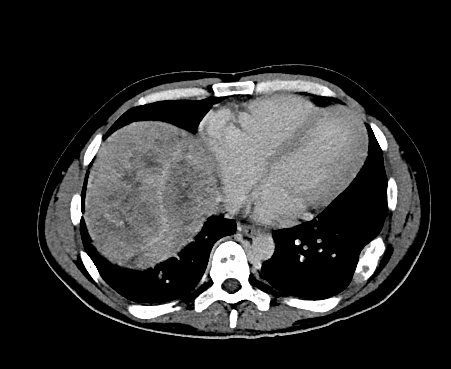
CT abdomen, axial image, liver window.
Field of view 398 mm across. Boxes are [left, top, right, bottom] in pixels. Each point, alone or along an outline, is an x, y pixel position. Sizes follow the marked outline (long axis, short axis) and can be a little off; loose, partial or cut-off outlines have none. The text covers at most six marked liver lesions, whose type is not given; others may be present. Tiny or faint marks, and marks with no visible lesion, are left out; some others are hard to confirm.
There is a large heterogeneous lesion mostly in the right hepatic lobe, abutting the liver capsule. Position: (140, 180).